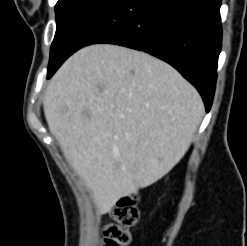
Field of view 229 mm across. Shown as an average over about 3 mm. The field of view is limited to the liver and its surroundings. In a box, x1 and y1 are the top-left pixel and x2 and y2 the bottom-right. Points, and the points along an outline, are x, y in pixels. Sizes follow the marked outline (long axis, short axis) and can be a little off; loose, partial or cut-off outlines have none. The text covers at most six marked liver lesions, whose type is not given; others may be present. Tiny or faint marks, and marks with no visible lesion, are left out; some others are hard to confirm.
Liver CT, portal venous phase, sagittal reconstruction, soft-tissue window, W 360 L 60.
FINDINGS: At least four marked liver lesions are seen on this plane. (1) Rounded hypoattenuating lesion, 11 x 9 mm, in the right hepatic lobe, anteriorly, within x1=81 y1=108 x2=90 y2=119. (2) Hypoattenuating lesion, 9 mm, in the right hepatic lobe, within x1=95 y1=83 x2=104 y2=92. (3) Hypoattenuating lesion, 5 mm, in the right hepatic lobe, within x1=130 y1=70 x2=134 y2=74. (4) 5 mm hypoattenuating lesion in the right hepatic lobe, within x1=115 y1=162 x2=119 y2=166. Lesions 3 and 4 are too small to characterize. Lesion 1's attenuation is about 80 HU; the adjacent liver is about 110 HU.
Impression: Multiple liver lesions in the right lobe, up to 1.1 cm here. All are hypoattenuating to the liver.